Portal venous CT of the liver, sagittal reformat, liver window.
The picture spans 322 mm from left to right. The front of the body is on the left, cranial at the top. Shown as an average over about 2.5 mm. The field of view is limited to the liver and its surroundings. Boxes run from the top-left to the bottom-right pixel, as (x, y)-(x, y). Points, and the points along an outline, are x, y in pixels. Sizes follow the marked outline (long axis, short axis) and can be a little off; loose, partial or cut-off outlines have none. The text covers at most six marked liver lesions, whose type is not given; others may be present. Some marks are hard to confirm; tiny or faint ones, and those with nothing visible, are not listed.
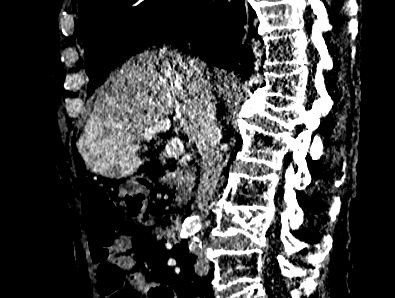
Findings: This plane shows two marked liver lesions. (1) Large slightly hypoattenuating mass lesion, in the left liver lobe, at (126, 95). (2) Round hypoattenuating lesion, 1.2 x 1.0 cm, in the left hepatic lobe, subcapsular, outline (114, 165) (120, 167) (120, 173) (118, 176) (110, 176) (107, 173) (107, 169). Lesion 1's attenuation is about 90 HU; the adjacent liver is about 105 HU. It could be a cluster of lesions or two adjacent lesions that have merged.
IMPRESSION: Two liver lesions in the left lobe on this plane.